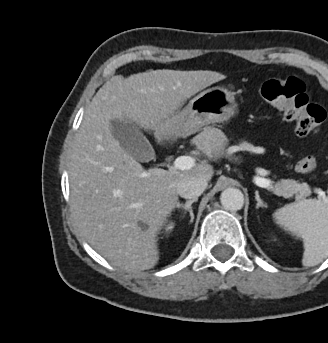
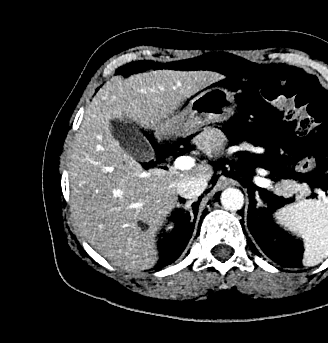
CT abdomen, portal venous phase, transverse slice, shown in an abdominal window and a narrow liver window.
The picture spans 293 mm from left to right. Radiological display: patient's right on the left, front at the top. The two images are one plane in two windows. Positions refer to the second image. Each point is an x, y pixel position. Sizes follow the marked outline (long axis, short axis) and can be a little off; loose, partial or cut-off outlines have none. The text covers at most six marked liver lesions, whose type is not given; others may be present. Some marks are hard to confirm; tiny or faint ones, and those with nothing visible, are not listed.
FINDINGS: A hypoattenuating lesion is seen in the right lobe; it measures about 11 x 9 mm on this slice. Its attenuation is about 15 HU; the adjacent liver is about 75 HU. Its margin is well defined. It lies at (143, 226).
Impression: Hypoattenuating lesion, 1.1 cm, in the right lobe.